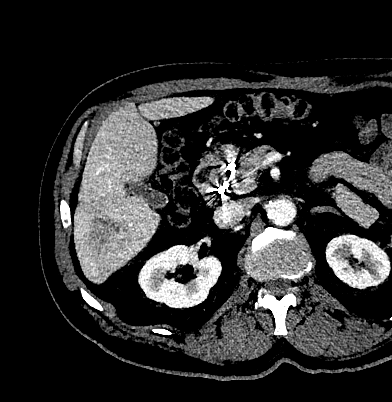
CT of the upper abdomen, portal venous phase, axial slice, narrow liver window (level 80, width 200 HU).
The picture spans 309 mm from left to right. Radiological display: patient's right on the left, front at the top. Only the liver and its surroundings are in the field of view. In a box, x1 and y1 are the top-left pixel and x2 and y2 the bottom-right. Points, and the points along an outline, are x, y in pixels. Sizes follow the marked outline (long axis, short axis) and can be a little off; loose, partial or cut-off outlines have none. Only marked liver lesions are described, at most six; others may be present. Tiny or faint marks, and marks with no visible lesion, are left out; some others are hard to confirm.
{"findings": "Hypoattenuating focal lesion in the right lobe. This slice passes near its lower end.", "appearance": "Its attenuation is about 80 HU; the adjacent liver is about 110 HU.", "position": "(105, 228).", "impression": "Hypoattenuating focal lesion in the right lobe on this slice."}